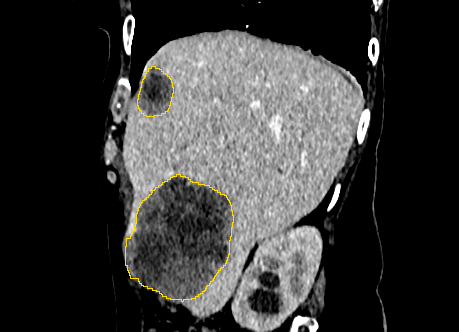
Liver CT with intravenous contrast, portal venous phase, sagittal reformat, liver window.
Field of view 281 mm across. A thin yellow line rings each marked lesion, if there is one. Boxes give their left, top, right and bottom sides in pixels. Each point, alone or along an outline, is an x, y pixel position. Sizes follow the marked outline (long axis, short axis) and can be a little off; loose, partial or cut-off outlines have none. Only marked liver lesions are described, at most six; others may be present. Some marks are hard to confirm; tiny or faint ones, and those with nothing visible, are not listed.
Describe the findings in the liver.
This plane shows two marked liver lesions. (1) Poorly enhancing, hypoattenuating mass lesion, 76 by 63 mm, in the right liver lobe, at (181, 239). (2) 30 by 20 mm hypoattenuating, poorly enhancing lesion in the right hepatic lobe, at (156, 92).
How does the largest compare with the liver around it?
Lesion 1's attenuation is about 40 HU; the adjacent liver is about 100 HU.